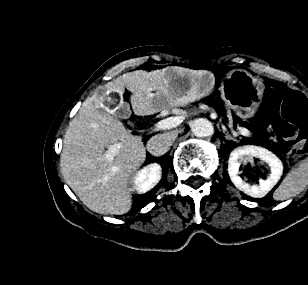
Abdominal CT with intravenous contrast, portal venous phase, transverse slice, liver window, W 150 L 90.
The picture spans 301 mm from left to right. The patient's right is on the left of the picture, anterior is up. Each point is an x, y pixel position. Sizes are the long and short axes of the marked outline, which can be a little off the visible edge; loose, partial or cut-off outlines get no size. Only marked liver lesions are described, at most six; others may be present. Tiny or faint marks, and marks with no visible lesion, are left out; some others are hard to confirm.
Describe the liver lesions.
A hypoattenuating mass lesion is seen in the liver.
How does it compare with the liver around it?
It is hypoattenuating to the liver parenchyma by about 25 HU (85 versus 110 HU). It could be a cluster of lesions or two adjacent lesions that have merged.
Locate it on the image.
It lies at (180, 83).